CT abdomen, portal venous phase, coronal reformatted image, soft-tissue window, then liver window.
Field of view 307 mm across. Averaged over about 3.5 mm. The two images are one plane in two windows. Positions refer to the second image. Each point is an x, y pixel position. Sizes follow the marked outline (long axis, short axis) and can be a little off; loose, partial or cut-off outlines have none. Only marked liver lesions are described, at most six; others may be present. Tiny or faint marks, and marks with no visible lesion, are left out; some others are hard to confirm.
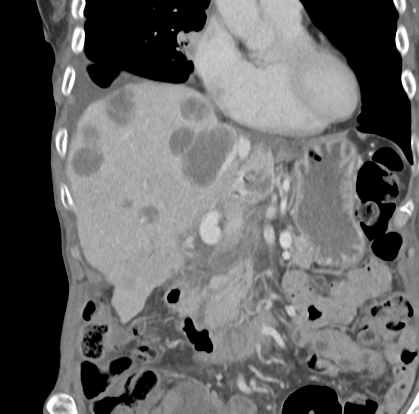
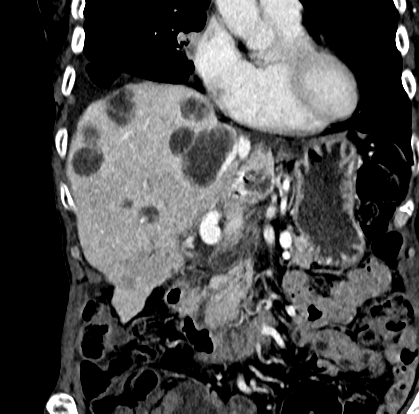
FINDINGS: This plane shows seven marked areas, which belong to five liver lesions. (1a) 49 by 44 mm hypoattenuating, poorly enhancing part in the liver, at (203, 152). (2a) Lobulated hypoattenuating, poorly enhancing part in the right lobe, 39 by 22 mm overall, at (87, 160). (2b) 29 by 23 mm poorly enhancing, hypoattenuating part in the right liver lobe, at (119, 105). (1b) 21 by 19 mm rounded poorly enhancing, hypoattenuating part in the liver, at (194, 108). (3) 19 by 17 mm poorly enhancing, hypoattenuating lesion in the liver, at (258, 183). (4) Hypoattenuating, poorly enhancing lesion, in the right liver lobe, at (150, 214). This plane passes near its edge. Part 1a's attenuation is about 45 HU; the adjacent liver is about 105 HU.
Summary: Multiple liver lesions, up to 4.9 cm here. All are hypoattenuating to the liver.